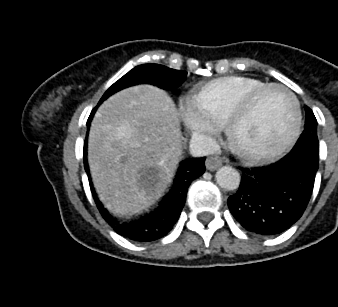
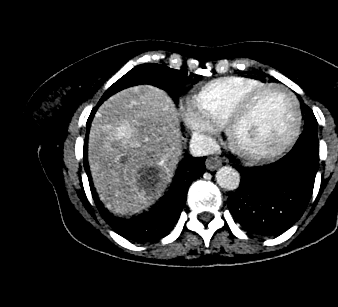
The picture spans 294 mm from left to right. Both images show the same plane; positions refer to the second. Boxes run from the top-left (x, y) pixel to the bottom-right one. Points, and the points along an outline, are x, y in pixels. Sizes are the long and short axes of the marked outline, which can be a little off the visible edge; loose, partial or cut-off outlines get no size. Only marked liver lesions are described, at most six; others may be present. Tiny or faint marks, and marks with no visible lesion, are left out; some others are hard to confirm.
Portal venous CT of the liver, transverse slice, shown in an abdominal window and a narrow liver window.
On this image: Two focal liver lesions are marked on this slice. (1) 2.7 x 2.5 cm rounded poorly enhancing, hypoattenuating lesion mainly in the right lobe, within (137, 166) to (165, 195). (2) Hypoattenuating lesion in the right lobe, at (123, 159). Lesion 1 is hypoattenuating to the liver parenchyma by about 40 HU (45 versus 85 HU).
IMPRESSION: Multiple liver lesions in the right lobe, up to 2.7 cm here.